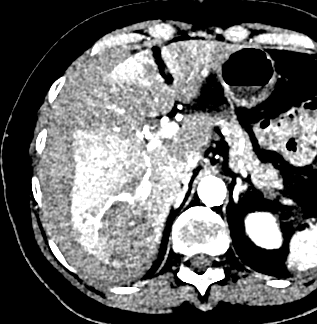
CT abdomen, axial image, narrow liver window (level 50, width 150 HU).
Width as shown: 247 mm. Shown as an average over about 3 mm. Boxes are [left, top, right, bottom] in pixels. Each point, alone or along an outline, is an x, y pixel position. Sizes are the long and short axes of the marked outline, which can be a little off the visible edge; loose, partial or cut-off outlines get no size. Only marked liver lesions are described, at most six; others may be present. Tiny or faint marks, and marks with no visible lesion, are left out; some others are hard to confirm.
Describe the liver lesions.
There is a large lesion in the right liver lobe. It is larger on the slices above.
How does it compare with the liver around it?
Its attenuation is heterogeneous.
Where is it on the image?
It lies at (126, 233).